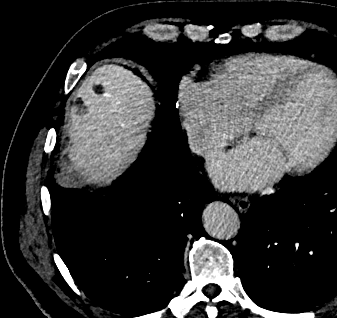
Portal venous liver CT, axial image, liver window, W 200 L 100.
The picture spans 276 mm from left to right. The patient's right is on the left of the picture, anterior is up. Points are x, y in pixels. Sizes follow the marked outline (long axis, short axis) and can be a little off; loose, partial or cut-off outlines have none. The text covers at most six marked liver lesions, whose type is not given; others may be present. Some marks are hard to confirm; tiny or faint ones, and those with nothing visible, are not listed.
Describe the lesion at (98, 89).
Hypoattenuating lesion in the liver. It is larger on the slices below.
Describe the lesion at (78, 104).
Poorly enhancing, hypoattenuating lesion in the right lobe, anteriorly, about 1.3 x 0.9 cm. It is hypoattenuating to the liver parenchyma by about 70 HU (55 versus 125 HU).